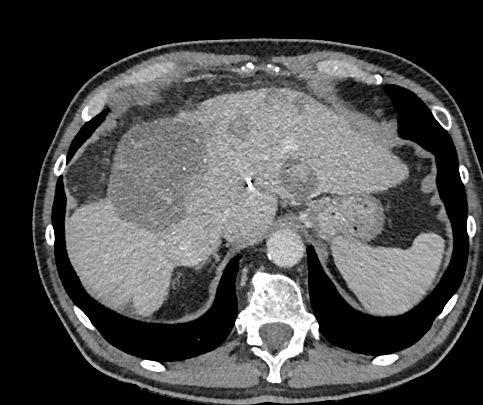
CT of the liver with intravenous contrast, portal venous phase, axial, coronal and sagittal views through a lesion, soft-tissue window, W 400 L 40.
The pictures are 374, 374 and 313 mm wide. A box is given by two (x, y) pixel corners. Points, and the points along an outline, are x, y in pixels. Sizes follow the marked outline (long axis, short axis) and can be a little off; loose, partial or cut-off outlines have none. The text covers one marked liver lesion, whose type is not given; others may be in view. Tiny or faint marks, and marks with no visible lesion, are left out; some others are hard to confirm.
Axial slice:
There is a hypoattenuating, poorly enhancing focal lesion in the left hepatic lobe, measuring about 1.9 x 1.5 cm. Its attenuation is about 60 HU; the adjacent liver is about 95 HU. Its edge follows (240, 115) (248, 119) (248, 131) (242, 137) (235, 137) (229, 133) (228, 125).
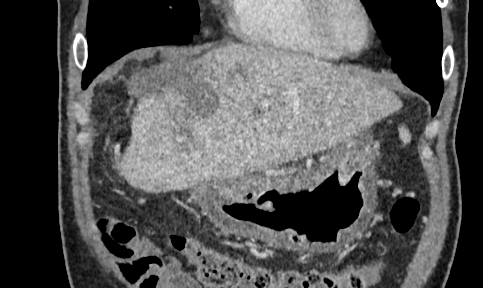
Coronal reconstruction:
Position: (237, 72).
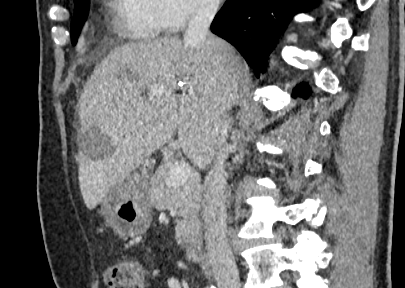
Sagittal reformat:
1.8 x 1.2 cm. Its edge follows (125, 65) (133, 67) (138, 75) (137, 80) (122, 79) (116, 77) (117, 69) (120, 66).
IMPRESSION: Hypoattenuating, poorly enhancing focal lesion in the left hepatic lobe.